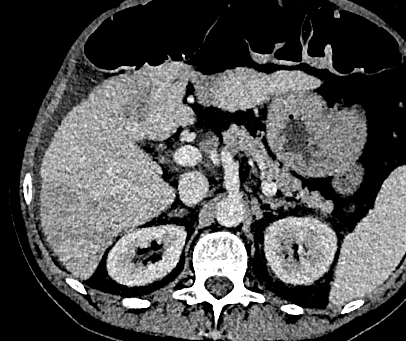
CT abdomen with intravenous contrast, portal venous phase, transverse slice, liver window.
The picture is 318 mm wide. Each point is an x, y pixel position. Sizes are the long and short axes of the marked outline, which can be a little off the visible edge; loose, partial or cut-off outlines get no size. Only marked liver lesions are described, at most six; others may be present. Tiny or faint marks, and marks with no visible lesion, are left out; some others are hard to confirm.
On this image: This slice shows at least two marked liver lesions. (1) Mildly hypoattenuating lesion in the liver, at (134, 92). This slice passes near its lower end. (2) Faintly hypoattenuating lesion in the left liver lobe, at (205, 85). Lesion 1's attenuation is about 60 HU; the adjacent liver is about 70 HU.
IMPRESSION: Multiple liver lesions.